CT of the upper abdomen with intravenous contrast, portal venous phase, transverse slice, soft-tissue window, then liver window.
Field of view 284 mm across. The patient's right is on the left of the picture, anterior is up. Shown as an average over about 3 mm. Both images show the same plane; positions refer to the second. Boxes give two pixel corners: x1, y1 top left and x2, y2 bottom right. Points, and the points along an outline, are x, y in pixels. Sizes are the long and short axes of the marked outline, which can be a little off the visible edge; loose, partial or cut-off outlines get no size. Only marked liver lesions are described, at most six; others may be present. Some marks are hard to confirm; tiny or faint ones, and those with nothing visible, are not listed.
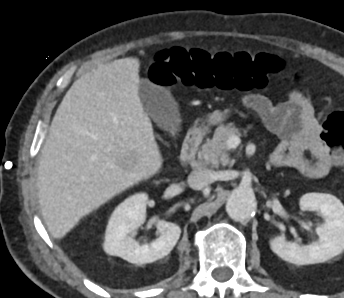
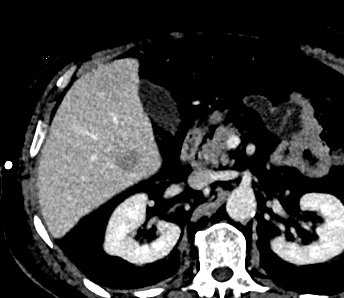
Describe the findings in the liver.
There is a hypoattenuating focal lesion in the right hepatic lobe, measuring about 21 x 17 mm.
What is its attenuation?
Its attenuation is about 80 HU; the adjacent liver is about 105 HU.
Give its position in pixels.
Location on the image: x1=116 y1=150 x2=139 y2=171.